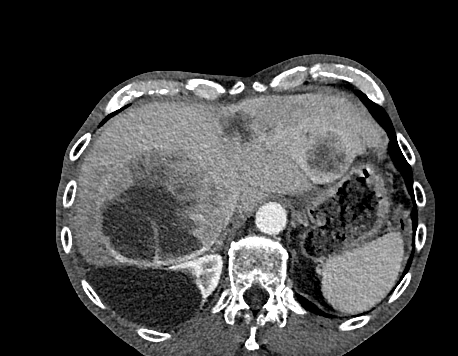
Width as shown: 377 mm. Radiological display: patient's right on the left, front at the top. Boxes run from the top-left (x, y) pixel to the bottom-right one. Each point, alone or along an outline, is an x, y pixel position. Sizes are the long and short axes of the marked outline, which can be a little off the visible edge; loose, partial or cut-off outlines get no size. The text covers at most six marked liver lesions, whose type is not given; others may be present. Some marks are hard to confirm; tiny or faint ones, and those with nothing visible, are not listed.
Liver CT, portal venous phase, axial image, liver window.
FINDINGS: This slice shows three marked liver lesions. (1) Rounded hypoattenuating lesion, 10.4 x 9.2 cm, mostly in the right hepatic lobe, within (101, 150) to (223, 262). (2) Hypoattenuating lesion, 3.6 x 3.4 cm, in the left liver lobe, within (307, 132) to (346, 174). (3) Poorly enhancing, hypoattenuating mass lesion, 3.1 x 2.6 cm, in the left lobe, within (219, 111) to (252, 143). Lesion 1's attenuation is about 45 HU; the adjacent liver is about 90 HU. It enhances only in part, measuring from about 15 to 90 HU.
Summary: Three liver lesions in both lobes, the largest 10.4 cm on this slice. All are hypoattenuating to the liver.